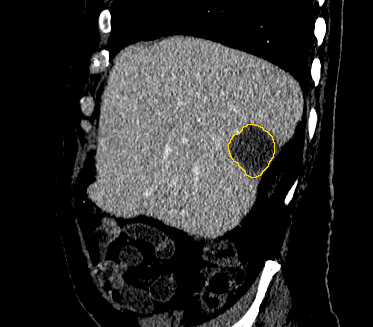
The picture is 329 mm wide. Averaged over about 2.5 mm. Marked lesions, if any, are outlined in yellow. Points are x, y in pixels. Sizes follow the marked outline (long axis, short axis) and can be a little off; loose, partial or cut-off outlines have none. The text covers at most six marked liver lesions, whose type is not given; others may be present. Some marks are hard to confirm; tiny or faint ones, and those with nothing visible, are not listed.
Portal venous liver CT, sagittal reformatted image, narrow liver window (level 90, width 180 HU).
FINDINGS: A hypoattenuating mass is seen in the right hepatic lobe, toward the back; it measures about 46 x 40 mm on this plane. Its attenuation is about 30 HU; the adjacent liver is about 95 HU.
IMPRESSION: Hypoattenuating mass in the right hepatic lobe, 4.6 cm on this plane.